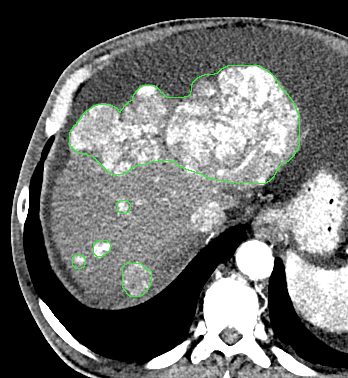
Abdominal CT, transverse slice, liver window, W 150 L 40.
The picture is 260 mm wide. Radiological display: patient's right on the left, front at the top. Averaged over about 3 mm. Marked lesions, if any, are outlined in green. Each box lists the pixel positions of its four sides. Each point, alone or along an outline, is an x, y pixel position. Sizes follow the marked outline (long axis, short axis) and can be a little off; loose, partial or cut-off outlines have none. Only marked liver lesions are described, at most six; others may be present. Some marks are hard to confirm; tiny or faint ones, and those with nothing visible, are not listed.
Findings: Five marked liver lesions are seen on this slice. (1) Lobulated hyperattenuating lesion in the liver, 172 x 88 mm overall, at (238, 125). (2) 25 x 22 mm rounded hyperattenuating lesion in the right hepatic lobe, posteriorly, at (136, 280). (3) Hyperattenuating lesion, 13 x 11 mm, in the right liver lobe, at (101, 247). (4) Round hyperattenuating focal lesion, 10 x 9 mm, in the right lobe, at (123, 206). (5) 10 x 9 mm rounded hyperattenuating lesion in the right hepatic lobe, toward the back, at (78, 261). Lesion 1 measures about 80 HU against about 25 HU in the liver around it. It is heterogeneous. It may consist of adjoining lesions.
Summary: Multiple liver lesions in both lobes, up to 17.2 cm here. All are hyperattenuating to the liver.